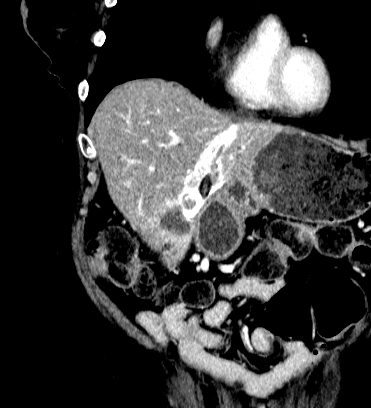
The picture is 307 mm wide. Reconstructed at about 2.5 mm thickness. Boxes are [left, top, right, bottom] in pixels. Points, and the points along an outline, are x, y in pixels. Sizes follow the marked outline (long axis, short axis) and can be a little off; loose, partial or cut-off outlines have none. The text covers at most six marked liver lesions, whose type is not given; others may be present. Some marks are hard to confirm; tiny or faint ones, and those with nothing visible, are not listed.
Abdominal CT, coronal reconstruction, liver window, W 200 L 60.
Findings: This plane shows two marked areas that join into one lesion outside it. (1a) 26 x 21 mm round hypoattenuating part in the liver, outline 173,208 180,208 187,217 189,222 189,228 187,232 178,234 166,230 161,226 160,224 161,217 166,211. (1b) Hyperattenuating part in the liver, at (191, 202). Part 1a is hypoattenuating to the liver parenchyma by about 70 HU (35 versus 105 HU).